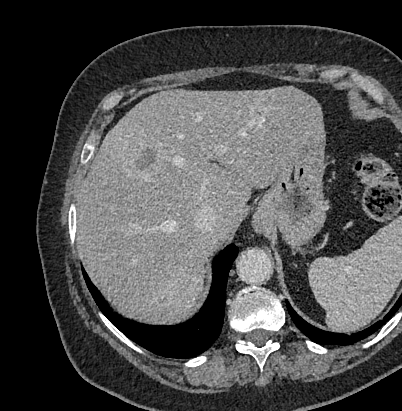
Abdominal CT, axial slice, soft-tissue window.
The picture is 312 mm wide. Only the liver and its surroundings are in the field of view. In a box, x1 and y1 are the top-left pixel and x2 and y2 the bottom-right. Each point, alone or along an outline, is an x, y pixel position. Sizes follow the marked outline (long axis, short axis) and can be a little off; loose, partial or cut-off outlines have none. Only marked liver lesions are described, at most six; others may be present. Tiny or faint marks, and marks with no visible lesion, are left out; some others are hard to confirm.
An ovoid hypoattenuating lesion is seen in the liver; it measures about 19 by 13 mm on this slice. Its attenuation is about 40 HU; the adjacent liver is about 85 HU. It lies within x1=136 y1=148 x2=155 y2=169.